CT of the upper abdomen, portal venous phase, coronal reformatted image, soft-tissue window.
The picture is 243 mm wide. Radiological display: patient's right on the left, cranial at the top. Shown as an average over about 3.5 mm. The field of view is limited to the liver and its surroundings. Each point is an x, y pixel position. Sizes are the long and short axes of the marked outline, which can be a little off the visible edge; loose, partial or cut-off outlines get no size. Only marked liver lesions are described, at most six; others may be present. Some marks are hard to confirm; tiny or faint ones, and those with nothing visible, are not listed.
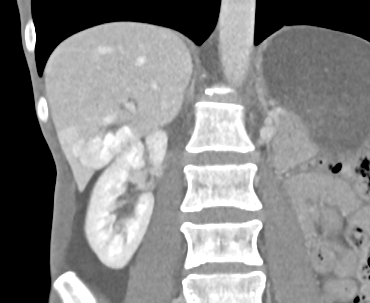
Findings: Hyperattenuating lesion in the right liver lobe, about 46 by 25 mm. It is hyperattenuating to the liver parenchyma by about 40 HU (175 versus 135 HU). It is heterogeneous, ranging from about 120 to 225 HU.
Conclusion: Hyperattenuating lesion in the right liver lobe, up to 4.6 cm here.